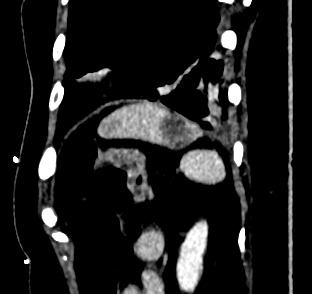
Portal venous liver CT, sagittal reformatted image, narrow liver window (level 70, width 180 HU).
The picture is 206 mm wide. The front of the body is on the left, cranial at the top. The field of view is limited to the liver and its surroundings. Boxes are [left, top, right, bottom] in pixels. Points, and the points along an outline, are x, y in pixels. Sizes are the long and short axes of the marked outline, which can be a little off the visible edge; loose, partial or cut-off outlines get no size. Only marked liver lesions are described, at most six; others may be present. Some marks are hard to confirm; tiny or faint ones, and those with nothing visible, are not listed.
{"findings": "There is a poorly enhancing, hypoattenuating lesion in the left lobe, measuring about 23 by 19 mm.", "appearance": "Its attenuation is about 40 HU; the adjacent liver is about 100 HU.", "position": "[162, 117, 191, 147].", "impression": "Poorly enhancing, hypoattenuating lesion, 2.3 cm, in the left lobe."}